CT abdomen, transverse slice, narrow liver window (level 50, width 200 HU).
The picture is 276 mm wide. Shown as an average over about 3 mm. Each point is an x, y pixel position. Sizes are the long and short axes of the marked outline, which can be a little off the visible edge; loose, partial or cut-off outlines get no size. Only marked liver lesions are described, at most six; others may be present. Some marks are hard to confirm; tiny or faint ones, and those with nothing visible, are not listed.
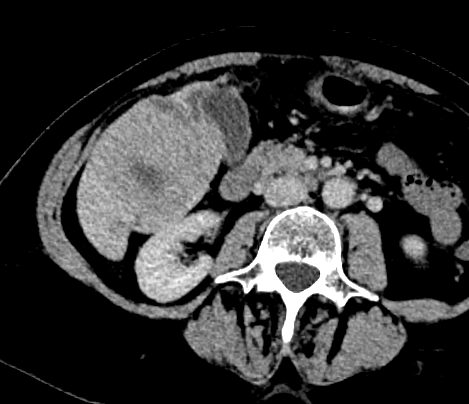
- Findings: There are at least three marked areas on this slice; they are parts of at least two liver lesions. (1a) Mildly hypoattenuating part in the right lobe, at (161, 192). This slice passes near its lower end. (1b) Hypoattenuating part in the liver, at (194, 101). It is larger on the slices above. (2) Hypoattenuating lesion, 1.5 x 0.8 cm, in the right liver lobe, anteriorly, at (165, 105).
- Appearance: Part 1a's attenuation is about 60 HU; the adjacent liver is about 70 HU.
- Impression: Multiple liver lesions. All are hypoattenuating to the liver.